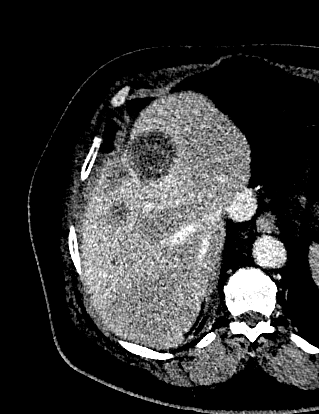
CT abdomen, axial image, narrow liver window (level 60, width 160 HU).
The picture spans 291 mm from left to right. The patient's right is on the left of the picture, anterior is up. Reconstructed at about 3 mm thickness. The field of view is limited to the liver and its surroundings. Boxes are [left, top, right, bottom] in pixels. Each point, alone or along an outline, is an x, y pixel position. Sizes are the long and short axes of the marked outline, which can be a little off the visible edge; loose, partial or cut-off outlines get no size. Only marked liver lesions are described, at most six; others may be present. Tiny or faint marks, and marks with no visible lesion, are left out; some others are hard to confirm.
FINDINGS: This slice shows two marked areas that join into one lesion outside it. (1a) Lobulated hypoattenuating part mainly in the right lobe, 72 x 45 mm overall, outline 154,130 168,135 175,145 176,156 168,172 156,179 143,181 139,179 136,173 129,167 128,177 119,185 110,187 106,180 107,168 117,163 122,164 128,168 128,144 137,135. (1b) 20 x 18 mm round hypoattenuating part in the right liver lobe, outline 118,203 123,203 129,211 126,216 125,221 122,221 119,223 112,220 110,221 109,217 111,207. Part 1a is hypoattenuating to the liver parenchyma by about 50 HU (25 versus 75 HU). It may consist of adjoining lesions.